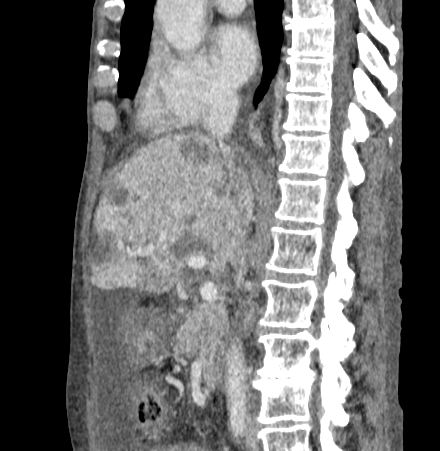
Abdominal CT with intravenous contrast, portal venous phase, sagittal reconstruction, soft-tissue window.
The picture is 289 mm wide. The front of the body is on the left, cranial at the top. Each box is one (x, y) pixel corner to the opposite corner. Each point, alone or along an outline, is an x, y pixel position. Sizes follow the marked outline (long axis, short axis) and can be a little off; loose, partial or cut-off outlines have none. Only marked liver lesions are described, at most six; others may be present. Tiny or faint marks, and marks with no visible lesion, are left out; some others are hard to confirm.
On this image: There are seven marked areas on this plane; they are parts of three liver lesions. (1a) Hypoattenuating part in the liver, at (187, 244). Only its margin lies in this plane. (1b) Hypoattenuating part in the left hepatic lobe, at (104, 241). Only its margin lies in this plane. (2) 22 x 15 mm ovoid hypoattenuating lesion in the liver, outline 188,137 193,137 199,142 206,143 209,146 211,156 208,161 197,164 196,162 187,159 180,153 180,143. (3) Rounded poorly enhancing, hypoattenuating lesion, 16 x 15 mm, in the left hepatic lobe, outline 116,183 122,184 127,189 128,199 124,205 113,205 107,199 108,190 112,184. (1c) Hypoattenuating part in the liver, at (222, 188). Only its margin lies in this plane. (1d) Hypoattenuating part, in the left liver lobe, at (158, 277). Only its margin lies in this plane. Part 1a measures about 60 HU against about 110 HU in the liver around it. It enhances only in part, measuring from about 35 to 105 HU.
Summary: Multiple liver lesions. All are hypoattenuating to the liver.